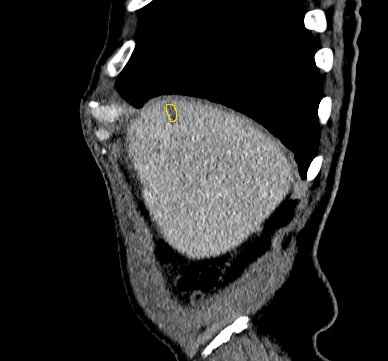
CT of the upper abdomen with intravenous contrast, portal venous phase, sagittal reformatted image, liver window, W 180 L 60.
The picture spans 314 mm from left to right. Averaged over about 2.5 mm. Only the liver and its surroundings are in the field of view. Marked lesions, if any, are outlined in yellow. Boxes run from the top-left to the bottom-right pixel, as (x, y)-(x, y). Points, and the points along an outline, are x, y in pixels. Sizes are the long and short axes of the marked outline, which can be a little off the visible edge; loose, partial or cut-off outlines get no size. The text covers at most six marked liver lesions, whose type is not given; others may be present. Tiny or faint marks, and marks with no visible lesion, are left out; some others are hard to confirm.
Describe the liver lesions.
Hypoattenuating lesion in the right liver lobe, about 1.3 x 0.6 cm.
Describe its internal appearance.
It measures about 40 HU against about 75 HU in the liver around it.